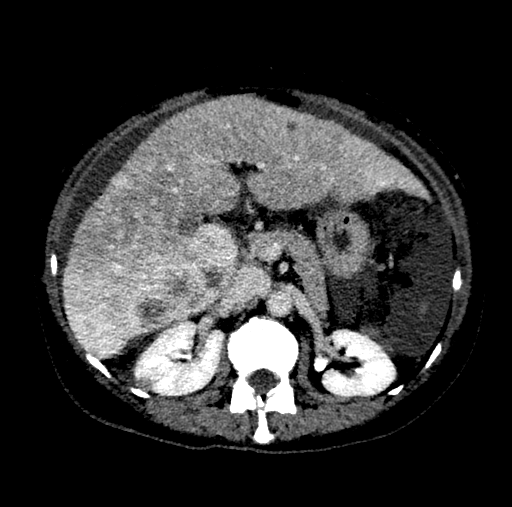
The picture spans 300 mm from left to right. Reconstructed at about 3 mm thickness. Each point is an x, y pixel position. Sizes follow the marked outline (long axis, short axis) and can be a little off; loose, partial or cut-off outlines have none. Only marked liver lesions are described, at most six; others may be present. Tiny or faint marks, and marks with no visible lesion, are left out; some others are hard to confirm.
CT of the upper abdomen with intravenous contrast, portal venous phase, transverse slice, liver window.
Findings: There are four marked areas on this slice; they are parts of three liver lesions. (1a) Hypoattenuating part, in the right hepatic lobe, at (153, 311). (2) Hypoattenuating, poorly enhancing lesion in the liver, at (186, 227). (1b) Rounded poorly enhancing, hypoattenuating part, 12 by 12 mm, in the liver, at (212, 277). (3) 6 mm hypoattenuating lesion in the left lobe, at (291, 126). Lesion 3 is too small to characterize. Part 1a measures about 75 HU against about 115 HU in the liver around it. It shows heterogeneous contrast enhancement, from about 45 to 110 HU. It could be a cluster of lesions or two adjacent lesions that have merged.
Summary: Multiple liver lesions in both lobes. All are hypoattenuating to the liver.